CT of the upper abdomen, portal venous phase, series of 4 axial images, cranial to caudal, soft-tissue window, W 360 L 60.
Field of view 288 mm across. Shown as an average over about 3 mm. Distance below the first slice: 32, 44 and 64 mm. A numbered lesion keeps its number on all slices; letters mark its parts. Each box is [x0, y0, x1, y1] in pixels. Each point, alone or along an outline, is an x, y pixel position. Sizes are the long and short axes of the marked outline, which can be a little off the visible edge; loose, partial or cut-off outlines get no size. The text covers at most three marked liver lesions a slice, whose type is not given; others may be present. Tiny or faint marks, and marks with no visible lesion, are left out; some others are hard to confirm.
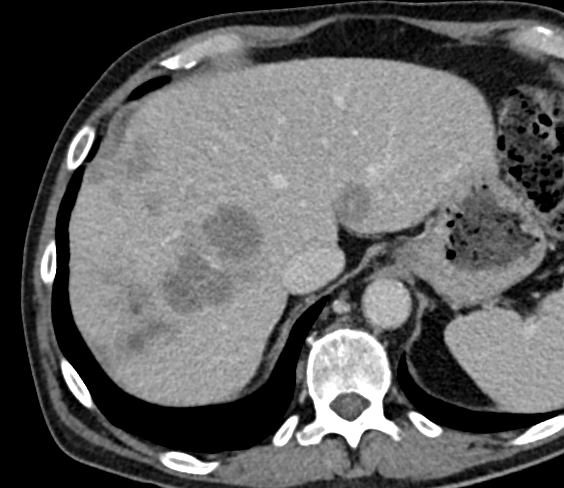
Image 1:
This slice shows at least five marked areas, which belong to at least three liver lesions. (1a) 64 x 36 mm hypoattenuating, poorly enhancing part mostly in the right hepatic lobe, within [161, 204, 263, 313]. (1b) Hypoattenuating part in the right lobe, toward the back, 38 x 22 mm overall, outline 124,283 138,283 145,287 149,293 149,314 170,324 173,331 168,336 154,340 145,351 133,356 126,356 117,347 120,337 133,324 133,319 127,313 122,301 121,285. (2a) Lobulated hypoattenuating part, in the right lobe, toward the front, abutting the liver capsule, at (138, 161). This slice passes near its upper end. Part 1a's attenuation is about 55 HU; the adjacent liver is about 105 HU.
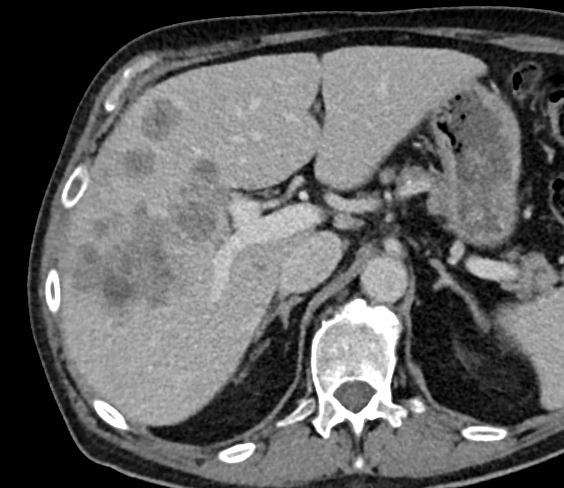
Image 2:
There are three marked areas on this slice; they are parts of two liver lesions. (2a) Hypoattenuating part, 96 x 56 mm overall, in the right lobe, outline 200,160 215,164 222,190 215,199 214,229 205,238 180,236 169,244 179,282 164,304 139,304 113,320 72,286 68,270 74,248 93,237 95,220 114,213 126,217 139,204 169,218. (3) 22 x 17 mm hypoattenuating lesion in the right lobe, anteriorly, within [142, 99, 180, 140]. (2b) 18 x 15 mm poorly enhancing, hypoattenuating part in the right liver lobe, toward the front, within [121, 149, 153, 176]. Part 2a's attenuation is about 65 HU; the adjacent liver is about 105 HU. It enhances only in part, measuring from about 35 to 95 HU.
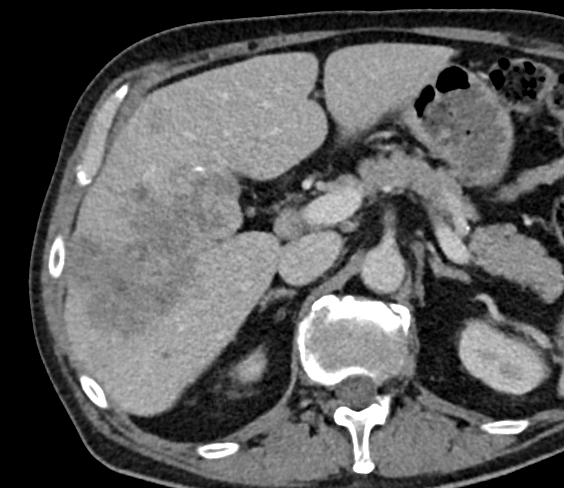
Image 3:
This slice shows three marked liver lesions. (2) Lobulated hypoattenuating mass lesion, 105 x 61 mm overall, in the right lobe, within [67, 164, 237, 337]. (3) Hypoattenuating lesion, in the right liver lobe, toward the front, at (156, 120). It is larger on the slices above. (4) 3 mm hypoattenuating lesion in the right hepatic lobe, posteriorly, within [163, 353, 168, 357]. At this size, lesion 4 is too small to characterize. Lesion 2's attenuation is about 70 HU; the adjacent liver is about 105 HU. It shows heterogeneous contrast enhancement, from about 45 to 100 HU.
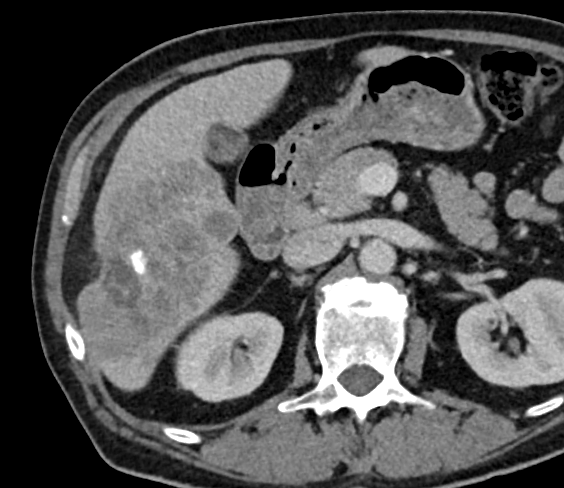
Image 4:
(2) A hypoattenuating mass is seen in the right lobe, subcapsular; it measures about 112 x 63 mm on this slice. It is hypoattenuating to the liver parenchyma by about 30 HU (70 versus 100 HU). It is heterogeneous, ranging from about 35 to 100 HU. Its bounding box is [79, 161, 236, 364].
IMPRESSION: Five marked liver lesions are seen on these slices.